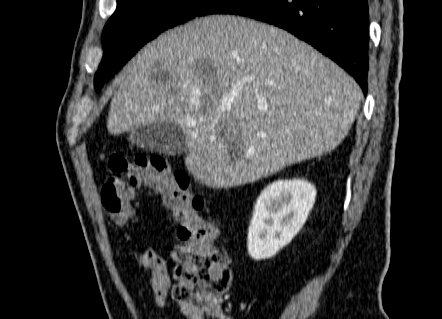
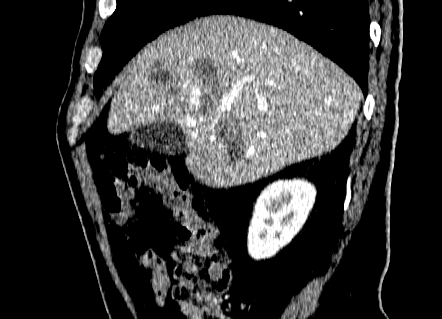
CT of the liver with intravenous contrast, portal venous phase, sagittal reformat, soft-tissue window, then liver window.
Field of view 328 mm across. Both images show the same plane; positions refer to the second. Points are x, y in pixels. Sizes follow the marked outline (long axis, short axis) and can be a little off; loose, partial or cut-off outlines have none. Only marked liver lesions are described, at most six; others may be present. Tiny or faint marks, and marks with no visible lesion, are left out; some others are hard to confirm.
Findings: Three marked liver lesions are seen on this plane. (1) Hypoattenuating, poorly enhancing mass, 42 by 19 mm overall, in the right hepatic lobe, at (204, 70). (2) Ovoid hypoattenuating, poorly enhancing mass lesion, 37 by 19 mm, in the right hepatic lobe, at (228, 129). (3) Hypoattenuating, poorly enhancing lesion in the right lobe, toward the front, at (166, 83). Lesion 1 is hypoattenuating to the liver parenchyma by about 40 HU (50 versus 90 HU). Its outline is notched, as when neighboring lesions touch.
Conclusion: Three liver lesions in the right lobe on this plane. All are hypoattenuating to the liver.